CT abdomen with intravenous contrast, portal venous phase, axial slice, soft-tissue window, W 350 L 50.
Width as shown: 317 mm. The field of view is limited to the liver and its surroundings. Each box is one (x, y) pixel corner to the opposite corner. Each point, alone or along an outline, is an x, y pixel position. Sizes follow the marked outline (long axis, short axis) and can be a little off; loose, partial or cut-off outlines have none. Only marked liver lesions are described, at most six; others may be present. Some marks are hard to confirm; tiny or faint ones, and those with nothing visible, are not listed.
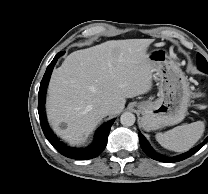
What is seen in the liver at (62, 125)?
Hypoattenuating lesion in the right liver lobe, posteriorly, about 14 by 12 mm. It is hypoattenuating to the liver parenchyma by about 60 HU (30 versus 90 HU). It is well defined.
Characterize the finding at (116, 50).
Round hypoattenuating lesion in the left liver lobe. This slice passes near its upper end. It is hypoattenuating to the liver parenchyma by about 20 HU (80 versus 100 HU).